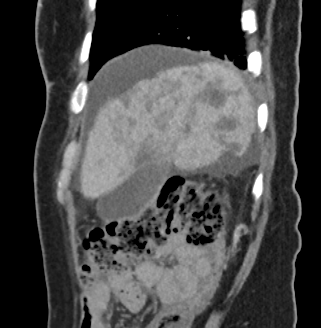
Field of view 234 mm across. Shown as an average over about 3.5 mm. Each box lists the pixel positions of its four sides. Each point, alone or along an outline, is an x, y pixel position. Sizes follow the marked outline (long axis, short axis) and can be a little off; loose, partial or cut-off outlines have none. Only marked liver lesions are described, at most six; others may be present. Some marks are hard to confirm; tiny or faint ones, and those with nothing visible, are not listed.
Portal venous liver CT, sagittal reconstruction, soft-tissue window.
FINDINGS: There are at least six marked areas on this plane; they are parts of at least four liver lesions. (1a) Large hypoattenuating part, in the right liver lobe, at (173, 110). (1b) Part in the right hepatic lobe, at (168, 152). (2) Hypoattenuating, poorly enhancing lesion, 2.8 x 1.7 cm overall, in the right hepatic lobe, toward the back, outline (221, 115) (232, 115) (237, 121) (236, 127) (231, 131) (225, 133) (224, 139) (227, 143) (238, 144) (238, 150) (229, 149) (228, 147) (218, 142) (215, 138) (217, 134) (215, 124). (3) Hypoattenuating focal lesion in the right hepatic lobe, at (120, 132). (1c) Hypoattenuating, poorly enhancing part, in the right liver lobe, at (127, 98). (4) Hypoattenuating focal lesion, 0.5 cm, in the right hepatic lobe, outline (130, 118) (133, 121) (132, 124) (129, 124) (128, 119). Lesion 4 is too small to characterize. Part 1a measures about 80 HU against about 100 HU in the liver around it. It is partially enhancing, ranging from about 35 to 105 HU. It may consist of adjoining lesions.
Impression: Multiple liver lesions in the right lobe.